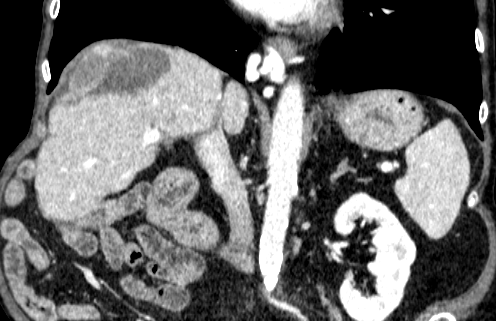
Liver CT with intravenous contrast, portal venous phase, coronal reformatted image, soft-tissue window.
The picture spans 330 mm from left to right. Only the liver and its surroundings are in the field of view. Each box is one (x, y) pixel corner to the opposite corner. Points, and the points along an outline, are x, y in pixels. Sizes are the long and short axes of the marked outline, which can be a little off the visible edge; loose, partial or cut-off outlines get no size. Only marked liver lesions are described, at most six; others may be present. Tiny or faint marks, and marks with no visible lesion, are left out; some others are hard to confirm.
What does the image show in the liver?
This plane shows a hypoattenuating lesion in the right lobe, abutting the liver capsule, about 71 x 39 mm.
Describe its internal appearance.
Its attenuation is about 60 HU; the adjacent liver is about 150 HU. It enhances only in part, measuring from about 25 to 115 HU.
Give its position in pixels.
Its outline runs through 113,41 132,42 133,44 156,47 165,51 169,62 168,70 154,85 143,89 138,94 107,92 106,94 90,95 83,92 81,100 73,103 75,90 71,80 75,63 79,57 89,51.